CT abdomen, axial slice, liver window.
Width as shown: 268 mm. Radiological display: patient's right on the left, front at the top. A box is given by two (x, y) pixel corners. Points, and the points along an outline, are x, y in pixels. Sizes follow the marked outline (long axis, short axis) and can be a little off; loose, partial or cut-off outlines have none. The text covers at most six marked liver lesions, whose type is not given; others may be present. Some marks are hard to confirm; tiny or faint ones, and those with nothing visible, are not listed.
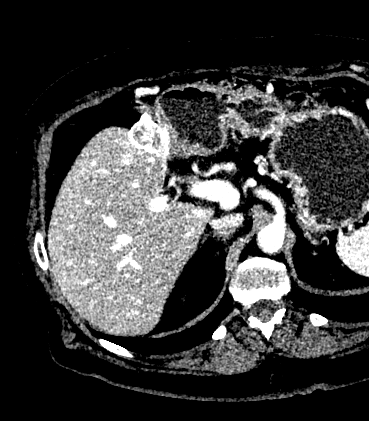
Description: There is a heterogeneous focal lesion in the liver, subcapsular. A markedly hyperattenuating focus of over 500 HU lies within it at (141, 121). Location on the image: (144, 133).
Conclusion: Heterogeneous focal lesion in the liver on this slice.